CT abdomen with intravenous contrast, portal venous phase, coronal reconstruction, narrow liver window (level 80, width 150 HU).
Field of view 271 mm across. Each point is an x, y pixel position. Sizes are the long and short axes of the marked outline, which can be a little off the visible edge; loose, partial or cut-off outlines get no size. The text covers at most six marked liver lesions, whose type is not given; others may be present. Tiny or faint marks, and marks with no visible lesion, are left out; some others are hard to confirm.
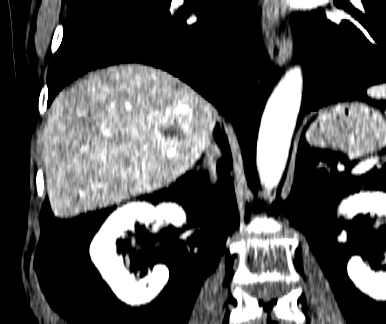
Description: This plane shows a hypoattenuating focal lesion in the right liver lobe. It measures about 70 HU against about 125 HU in the liver around it. Location on the image: (170, 129).
Conclusion: Hypoattenuating focal lesion in the right liver lobe.